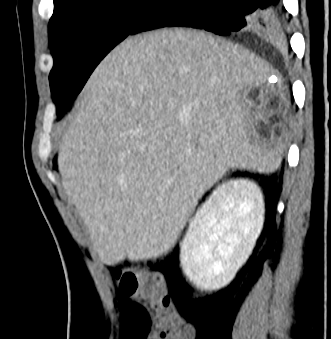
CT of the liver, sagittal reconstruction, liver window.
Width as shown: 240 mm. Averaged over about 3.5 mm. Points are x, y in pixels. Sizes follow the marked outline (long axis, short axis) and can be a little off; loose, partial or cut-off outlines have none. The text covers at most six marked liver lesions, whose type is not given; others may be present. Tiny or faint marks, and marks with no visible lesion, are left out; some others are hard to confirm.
Description: An ovoid hypoattenuating lesion is seen in the right liver lobe, posteriorly; it measures about 44 x 33 mm on this plane. Its attenuation is about 55 HU; the adjacent liver is about 80 HU. Its attenuation is heterogeneous, from about 20 to 75 HU.
IMPRESSION: Ovoid hypoattenuating lesion in the right liver lobe, 4.4 cm on this plane.